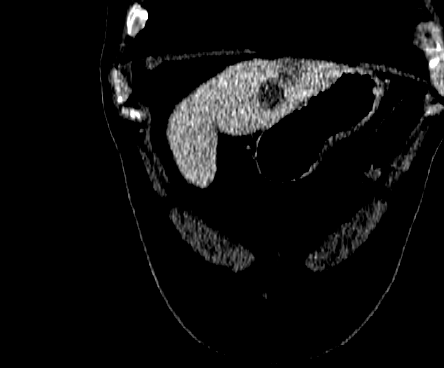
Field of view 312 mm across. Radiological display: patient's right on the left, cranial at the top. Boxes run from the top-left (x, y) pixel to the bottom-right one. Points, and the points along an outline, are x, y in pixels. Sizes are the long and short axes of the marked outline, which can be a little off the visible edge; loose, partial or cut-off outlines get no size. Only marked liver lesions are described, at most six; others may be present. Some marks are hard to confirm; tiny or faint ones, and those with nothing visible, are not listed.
Abdominal CT, portal venous phase, coronal reconstruction, liver window.
There is a hypoattenuating lesion in the left liver lobe, measuring about 42 by 21 mm overall. It measures about 60 HU against about 115 HU in the liver around it. It is partially enhancing, ranging from about 30 to 90 HU. It may consist of adjoining lesions. Outline: 287,58 299,60 302,65 302,72 298,79 292,81 291,84 286,85 285,101 279,105 278,108 272,108 271,110 263,108 263,106 259,103 257,96 259,87 262,82 275,79 278,74 279,63 281,60 286,60.